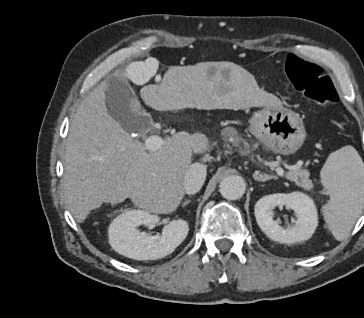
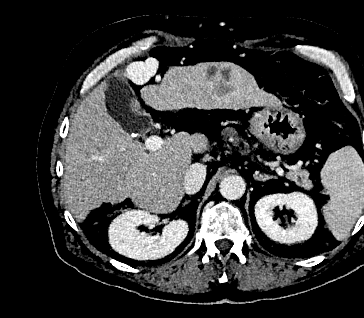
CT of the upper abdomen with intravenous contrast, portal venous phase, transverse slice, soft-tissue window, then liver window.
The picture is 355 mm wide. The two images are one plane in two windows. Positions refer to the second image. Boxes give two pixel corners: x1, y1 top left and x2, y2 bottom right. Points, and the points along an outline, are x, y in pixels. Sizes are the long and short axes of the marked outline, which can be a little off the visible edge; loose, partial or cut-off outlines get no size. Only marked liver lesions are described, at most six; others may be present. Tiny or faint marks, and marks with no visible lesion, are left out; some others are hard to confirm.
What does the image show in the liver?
There is a hypoattenuating mass in the left hepatic lobe, measuring about 3.4 x 2.4 cm.
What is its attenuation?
It is hypoattenuating to the liver parenchyma by about 25 HU (60 versus 85 HU).
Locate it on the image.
Outline: 211,64 218,68 222,68 225,66 228,66 231,68 231,77 229,82 232,86 232,89 229,92 222,95 218,95 214,91 214,82 212,79 208,78 206,75 206,67.